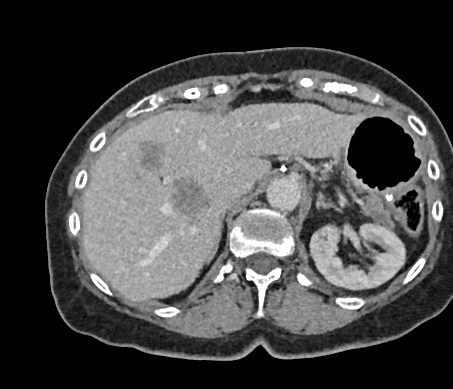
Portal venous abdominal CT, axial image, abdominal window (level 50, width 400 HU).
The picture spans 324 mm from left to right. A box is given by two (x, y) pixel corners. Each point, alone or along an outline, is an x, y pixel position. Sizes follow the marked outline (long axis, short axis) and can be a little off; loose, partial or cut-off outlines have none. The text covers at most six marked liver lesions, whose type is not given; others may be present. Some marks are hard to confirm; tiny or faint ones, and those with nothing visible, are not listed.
Two marked liver lesions are seen on this slice. (1) Hypoattenuating, poorly enhancing mass lesion, 3.2 x 2.6 cm, mainly in the right lobe, within (171, 178)-(210, 215). (2) Round hypoattenuating focal lesion, in the right hepatic lobe, at (151, 154). It is larger on the slices below. Lesion 1 is hypoattenuating to the liver parenchyma by about 45 HU (60 versus 105 HU).